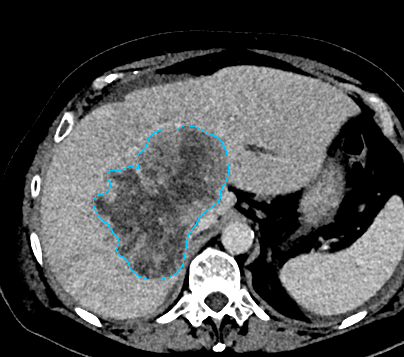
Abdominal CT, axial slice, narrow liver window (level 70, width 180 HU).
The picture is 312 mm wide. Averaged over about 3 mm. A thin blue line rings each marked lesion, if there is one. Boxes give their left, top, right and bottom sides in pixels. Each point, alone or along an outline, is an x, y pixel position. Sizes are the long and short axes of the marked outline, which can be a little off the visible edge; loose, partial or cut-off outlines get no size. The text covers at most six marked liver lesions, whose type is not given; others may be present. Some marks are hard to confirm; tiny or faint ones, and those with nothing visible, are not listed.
FINDINGS: This slice shows a hypoattenuating mass lesion in the liver, about 123 x 85 mm. Its attenuation is about 45 HU; the adjacent liver is about 90 HU.
IMPRESSION: Hypoattenuating mass lesion, 12.3 cm, in the liver.